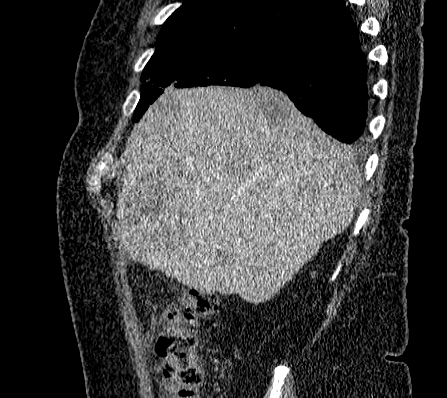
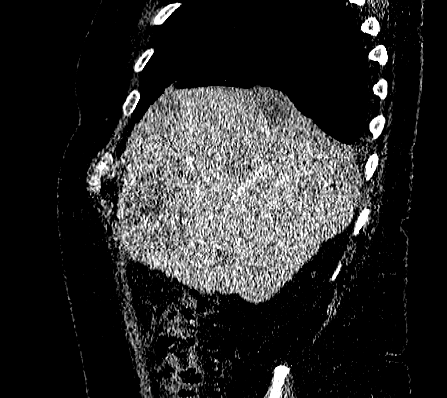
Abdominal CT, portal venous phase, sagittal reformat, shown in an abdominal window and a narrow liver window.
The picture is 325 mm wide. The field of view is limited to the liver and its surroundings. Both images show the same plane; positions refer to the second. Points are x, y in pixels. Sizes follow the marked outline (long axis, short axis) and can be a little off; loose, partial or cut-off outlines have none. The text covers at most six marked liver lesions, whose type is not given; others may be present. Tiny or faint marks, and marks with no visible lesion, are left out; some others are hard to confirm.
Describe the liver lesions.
This plane shows at least four marked liver lesions. (1) Large hypoattenuating mass lesion mainly in the right lobe, at (156, 202). (2) Poorly enhancing, hypoattenuating focal lesion, 24 x 20 mm, in the right hepatic lobe, at (274, 115). (3) Hypoattenuating mass lesion, in the right lobe, at (239, 165). (4) 13 x 11 mm poorly enhancing, hypoattenuating lesion in the right liver lobe, at (224, 257).
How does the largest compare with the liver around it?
Lesion 1's attenuation is about 70 HU; the adjacent liver is about 90 HU. Its outline is notched, as when neighboring lesions touch.